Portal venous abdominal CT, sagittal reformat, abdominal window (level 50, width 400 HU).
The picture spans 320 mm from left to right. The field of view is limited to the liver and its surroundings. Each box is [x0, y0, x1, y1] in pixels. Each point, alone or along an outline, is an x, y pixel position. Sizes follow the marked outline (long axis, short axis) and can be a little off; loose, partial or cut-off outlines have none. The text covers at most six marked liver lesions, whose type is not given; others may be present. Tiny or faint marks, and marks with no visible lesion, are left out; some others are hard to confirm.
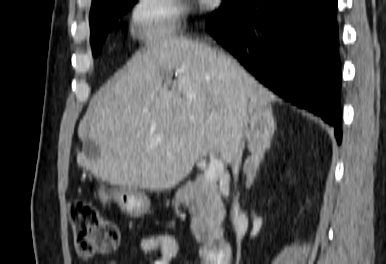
An oval hypoattenuating lesion is seen in the left lobe, abutting the liver capsule; it measures about 21 x 15 mm on this plane. It measures about 15 HU against about 90 HU in the liver around it. It is well circumscribed. Location on the image: [81, 138, 100, 158].